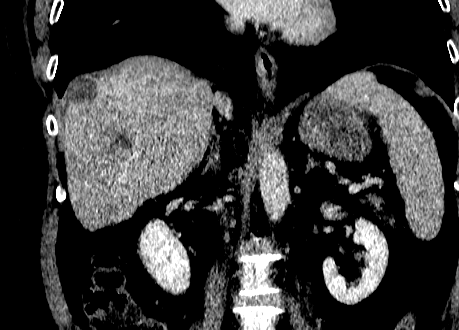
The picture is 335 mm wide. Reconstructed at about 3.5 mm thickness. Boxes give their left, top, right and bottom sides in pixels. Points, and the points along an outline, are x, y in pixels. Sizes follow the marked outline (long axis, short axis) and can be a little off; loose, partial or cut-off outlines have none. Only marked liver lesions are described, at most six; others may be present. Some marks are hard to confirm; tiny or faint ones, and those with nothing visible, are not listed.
Liver CT, coronal reformat, liver window.
Two marked liver lesions are seen on this plane. (1) Rounded hypoattenuating lesion, 23 x 20 mm, in the right hepatic lobe, abutting the liver capsule, outline (77, 77) (90, 78) (96, 84) (96, 95) (89, 102) (73, 102) (69, 99) (68, 90) (74, 79). (2) Hypoattenuating lesion in the right hepatic lobe, at (120, 140). This plane passes near its edge. Lesion 1's attenuation is about 45 HU; the adjacent liver is about 80 HU.